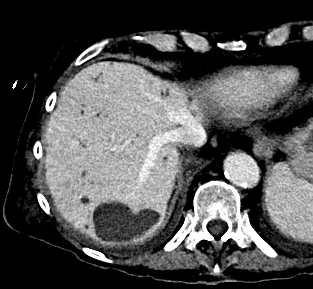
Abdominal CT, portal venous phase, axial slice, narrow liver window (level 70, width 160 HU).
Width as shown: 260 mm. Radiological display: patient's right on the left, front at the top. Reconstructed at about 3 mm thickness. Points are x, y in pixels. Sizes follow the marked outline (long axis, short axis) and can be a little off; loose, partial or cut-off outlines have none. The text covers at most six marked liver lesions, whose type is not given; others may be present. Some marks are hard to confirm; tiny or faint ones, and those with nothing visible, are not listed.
FINDINGS: At least three marked liver lesions are seen on this slice. (1) Hypoattenuating lesion, 5.5 x 3.4 cm, in the right lobe, toward the back, at (114, 222). (2) 0.6 cm hypoattenuating focal lesion in the right lobe, posteriorly, at (85, 200). (3) 0.4 cm hypoattenuating lesion in the liver, at (165, 158). Lesion 3 is too small to characterize. Lesion 1 is hypoattenuating to the liver parenchyma by about 75 HU (25 versus 100 HU). It is well circumscribed.
Summary: Multiple liver lesions, up to 5.5 cm here. All are hypoattenuating to the liver.